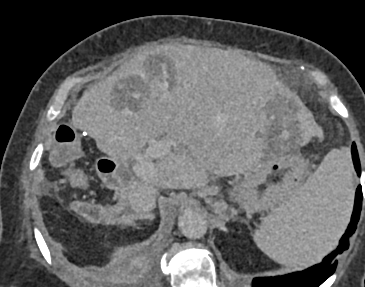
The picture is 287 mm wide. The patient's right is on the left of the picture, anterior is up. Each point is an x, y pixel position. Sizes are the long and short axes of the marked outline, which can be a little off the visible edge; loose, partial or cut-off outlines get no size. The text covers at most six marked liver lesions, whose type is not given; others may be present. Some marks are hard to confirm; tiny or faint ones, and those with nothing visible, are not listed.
Portal venous CT of the liver, transverse slice, abdominal window (level 50, width 400 HU).
- Findings: This slice shows at least three marked liver lesions. (1) Poorly enhancing, hypoattenuating lesion, 55 by 36 mm, in the liver, at (281, 138). (2) Round poorly enhancing, hypoattenuating mass, 34 by 30 mm, in the liver, at (129, 93). (3) Ovoid hypoattenuating lesion, 30 by 23 mm, in the liver, at (160, 66).
- Appearance: Lesion 1's attenuation is about 50 HU; the adjacent liver is about 80 HU.
- Impression: Multiple liver lesions, up to 5.5 cm here. All are hypoattenuating to the liver.